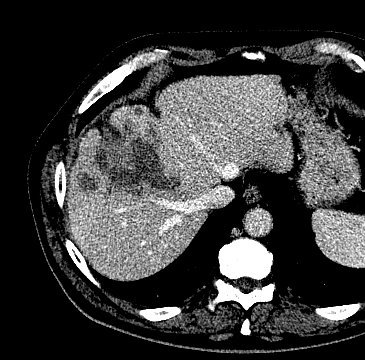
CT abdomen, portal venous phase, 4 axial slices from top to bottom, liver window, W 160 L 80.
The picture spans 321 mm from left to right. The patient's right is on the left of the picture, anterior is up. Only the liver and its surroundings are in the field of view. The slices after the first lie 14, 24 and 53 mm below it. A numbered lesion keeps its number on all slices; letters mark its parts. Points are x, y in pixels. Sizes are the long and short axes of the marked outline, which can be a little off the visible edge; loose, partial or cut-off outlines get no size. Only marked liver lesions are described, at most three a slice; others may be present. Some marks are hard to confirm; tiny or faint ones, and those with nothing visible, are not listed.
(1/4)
One marked liver lesion appears as two separate parts on this slice. (1a) Large lobulated hypoattenuating, poorly enhancing part mostly in the right hepatic lobe, at (132, 164). (1b) Hypoattenuating, poorly enhancing part, 1.0 x 0.9 cm, in the right lobe, toward the front, at (138, 111). Part 1a measures about 55 HU against about 90 HU in the liver around it. It could be a cluster of lesions or two adjacent lesions that have merged.
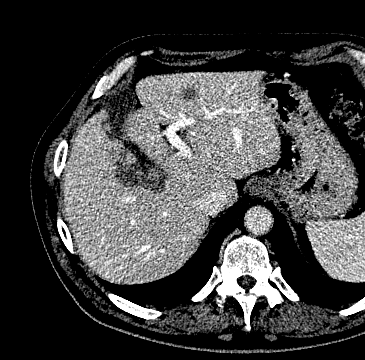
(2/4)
Two marked liver lesions are seen on this slice. (1) Lobulated poorly enhancing, hypoattenuating lesion in the right liver lobe, at (133, 175). It is larger on the slices above. (2) 1.3 x 1.1 cm hypoattenuating, poorly enhancing lesion in the left liver lobe, at (190, 93). Lesion 1's attenuation is about 50 HU; the adjacent liver is about 90 HU. It may consist of adjoining lesions.
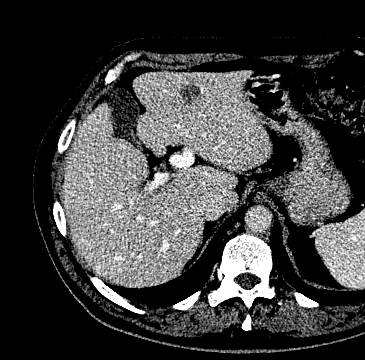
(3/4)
(2) There is a hypoattenuating, poorly enhancing focal lesion in the left hepatic lobe, measuring about 1.8 x 1.6 cm. It is hypoattenuating to the liver parenchyma by about 45 HU (50 versus 95 HU).
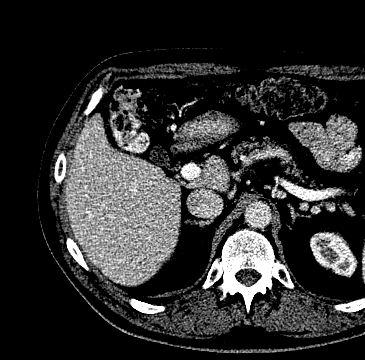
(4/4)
No focal liver lesion is marked on this slice.
Summary: Two marked liver lesions are seen on these slices in both lobes.